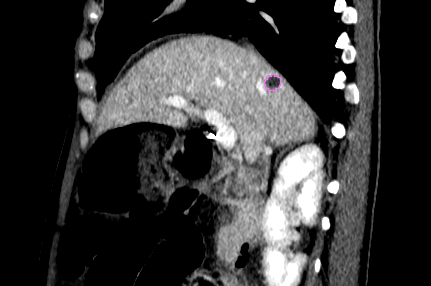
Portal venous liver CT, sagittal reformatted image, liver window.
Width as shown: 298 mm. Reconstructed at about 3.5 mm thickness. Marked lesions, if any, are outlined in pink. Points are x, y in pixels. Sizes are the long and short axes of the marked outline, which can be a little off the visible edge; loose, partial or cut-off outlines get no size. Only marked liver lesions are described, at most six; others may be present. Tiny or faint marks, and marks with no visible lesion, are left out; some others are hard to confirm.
On this image: A hypoattenuating lesion is seen in the liver; it measures about 11 by 9 mm on this plane. It measures about 40 HU against about 130 HU in the liver around it. It is well circumscribed.
IMPRESSION: Hypoattenuating lesion in the liver, 1.1 cm on this plane.